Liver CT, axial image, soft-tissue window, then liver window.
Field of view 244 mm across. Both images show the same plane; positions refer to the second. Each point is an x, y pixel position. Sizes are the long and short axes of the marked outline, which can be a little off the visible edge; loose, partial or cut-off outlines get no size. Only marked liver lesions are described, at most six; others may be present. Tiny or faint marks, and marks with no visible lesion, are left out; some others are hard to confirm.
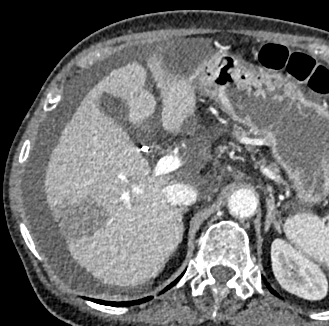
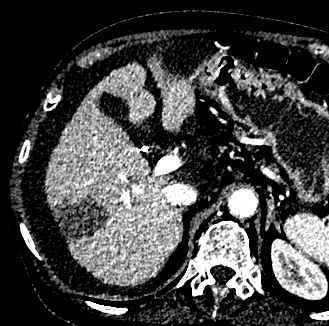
Findings: A hypoattenuating mass lesion is seen in the right lobe, toward the back; it measures about 39 x 30 mm on this slice. Its attenuation is about 65 HU; the adjacent liver is about 120 HU. It is well circumscribed.
Summary: Hypoattenuating mass lesion in the right lobe, 3.9 cm on this slice.